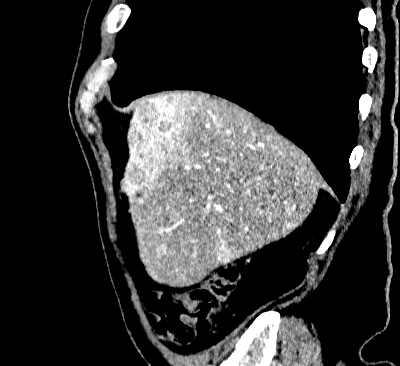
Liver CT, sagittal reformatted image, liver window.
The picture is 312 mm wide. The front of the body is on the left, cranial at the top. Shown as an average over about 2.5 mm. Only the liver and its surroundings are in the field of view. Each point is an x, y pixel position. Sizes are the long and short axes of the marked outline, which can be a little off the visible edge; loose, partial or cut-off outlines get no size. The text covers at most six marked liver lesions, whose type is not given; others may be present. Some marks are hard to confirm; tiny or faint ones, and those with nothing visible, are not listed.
FINDINGS: There are at least seven marked areas on this plane; they are parts of at least six liver lesions. (1a) Part in the right liver lobe, toward the front, at (137, 174). (2) Lesion, in the right lobe, anteriorly, at (148, 111). (3) Hyperattenuating lesion in the right liver lobe, at (226, 255). (4) Lesion in the right liver lobe, toward the front, at (139, 141). (5) Hyperattenuating lesion, in the right hepatic lobe, posteriorly, subcapsular, at (291, 224). (6) 7 mm lesion in the right liver lobe, at (164, 126). Lesion 6 is too small to characterize.
Summary: Multiple liver lesions in the right lobe.